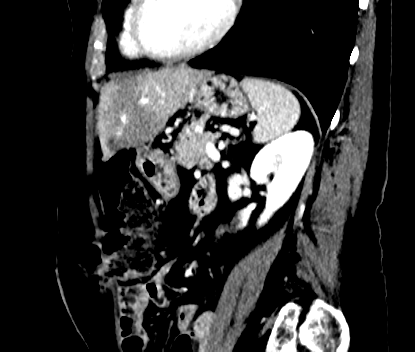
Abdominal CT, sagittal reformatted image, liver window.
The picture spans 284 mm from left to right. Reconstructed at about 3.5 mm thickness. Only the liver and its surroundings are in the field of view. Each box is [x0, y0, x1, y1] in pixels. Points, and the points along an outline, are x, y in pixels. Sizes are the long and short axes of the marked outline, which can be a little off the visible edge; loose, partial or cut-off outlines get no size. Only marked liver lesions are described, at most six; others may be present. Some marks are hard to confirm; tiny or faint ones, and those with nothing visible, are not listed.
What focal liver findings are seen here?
There is a hypoattenuating focal lesion in the left hepatic lobe, subcapsular, measuring about 1.1 x 0.9 cm.
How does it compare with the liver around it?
It is hypoattenuating to the liver parenchyma by about 30 HU (65 versus 95 HU).
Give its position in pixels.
Outline: 112,137 117,137 118,139 122,140 123,143 120,148 108,148 107,141.